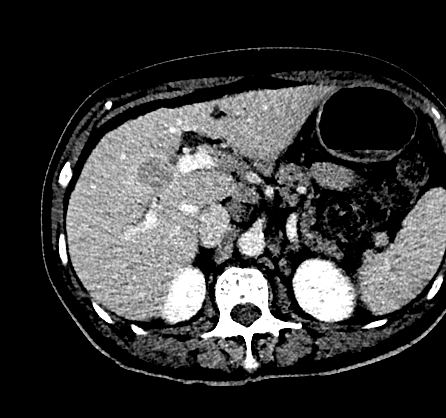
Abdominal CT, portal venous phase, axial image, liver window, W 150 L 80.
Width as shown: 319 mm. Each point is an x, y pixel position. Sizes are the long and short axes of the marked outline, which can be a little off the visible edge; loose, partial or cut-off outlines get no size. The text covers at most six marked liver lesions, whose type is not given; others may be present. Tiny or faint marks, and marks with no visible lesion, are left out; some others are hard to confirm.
Findings: Hypoattenuating lesion in the liver, about 26 by 20 mm. It is hypoattenuating to the liver parenchyma by about 20 HU (85 versus 105 HU).
IMPRESSION: Hypoattenuating lesion, 2.6 cm, in the liver.